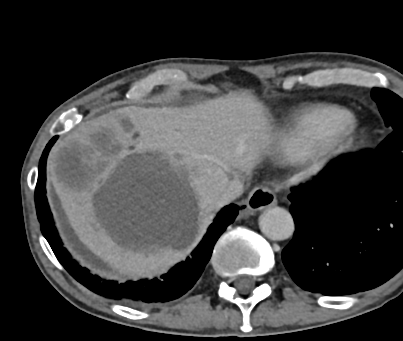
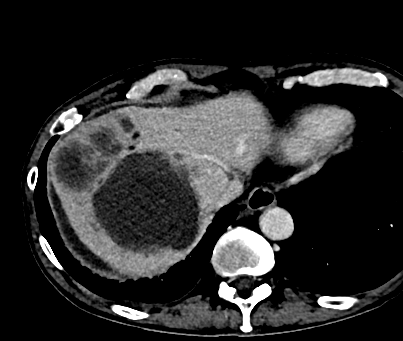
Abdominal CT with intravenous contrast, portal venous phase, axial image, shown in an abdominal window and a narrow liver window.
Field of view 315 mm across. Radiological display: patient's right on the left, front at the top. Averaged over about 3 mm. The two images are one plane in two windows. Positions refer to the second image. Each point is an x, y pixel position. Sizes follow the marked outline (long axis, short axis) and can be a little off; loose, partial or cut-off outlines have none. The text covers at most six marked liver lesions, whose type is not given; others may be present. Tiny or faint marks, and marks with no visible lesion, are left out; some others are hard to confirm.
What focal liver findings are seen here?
One marked liver lesion appears as two separate parts on this slice. (1a) Lobulated hypoattenuating part, 12.9 x 8.6 cm overall, mainly in the right lobe, at (146, 203). (1b) 1.3 x 1.0 cm oval hypoattenuating part in the right lobe, at (126, 124).
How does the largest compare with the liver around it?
Part 1a is hypoattenuating to the liver parenchyma by about 55 HU (30 versus 85 HU). It may consist of adjoining lesions.